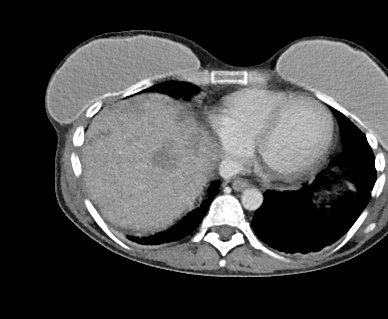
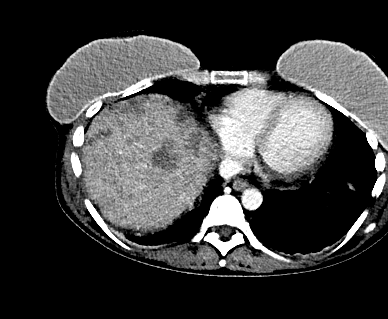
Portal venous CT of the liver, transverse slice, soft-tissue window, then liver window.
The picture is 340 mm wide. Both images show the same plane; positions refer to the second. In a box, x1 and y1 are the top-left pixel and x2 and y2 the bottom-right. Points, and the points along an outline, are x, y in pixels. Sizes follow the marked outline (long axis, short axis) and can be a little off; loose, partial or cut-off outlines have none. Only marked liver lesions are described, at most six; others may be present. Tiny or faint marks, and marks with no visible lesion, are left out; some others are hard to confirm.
- Findings: At least four marked liver lesions are seen on this slice. (1) Round hypoattenuating lesion, 2.8 x 2.6 cm, mostly in the right hepatic lobe, outline 166,141 171,141 181,155 180,161 177,167 170,172 161,170 153,166 151,162 152,154. (2) Oval poorly enhancing, hypoattenuating focal lesion, in the liver, at (183, 117). It is larger on the slices below. (3) Hypoattenuating lesion, in the right lobe, at (135, 106). (4) Poorly enhancing, hypoattenuating lesion, in the right liver lobe, at (105, 133).
- Appearance: Lesion 1 measures about 55 HU against about 85 HU in the liver around it.
- Impression: Multiple liver lesions. All are hypoattenuating to the liver.